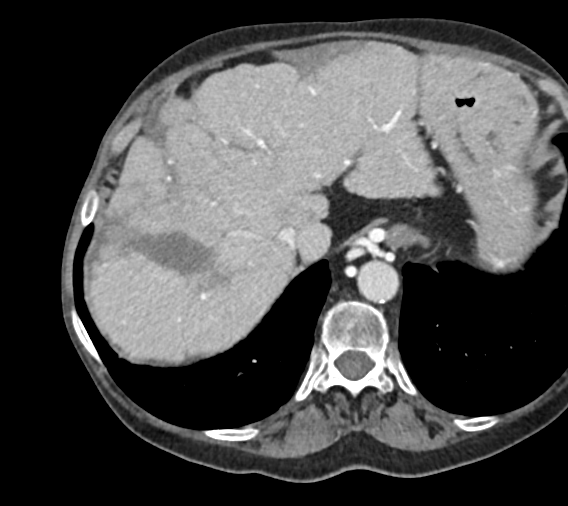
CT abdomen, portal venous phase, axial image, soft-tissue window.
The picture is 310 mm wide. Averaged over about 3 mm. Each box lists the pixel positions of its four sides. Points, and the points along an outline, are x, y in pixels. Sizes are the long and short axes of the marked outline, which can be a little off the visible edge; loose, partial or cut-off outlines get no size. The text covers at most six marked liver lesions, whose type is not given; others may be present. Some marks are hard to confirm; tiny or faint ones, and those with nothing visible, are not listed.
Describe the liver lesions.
Hypoattenuating mass in the right lobe.
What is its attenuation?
It is hypoattenuating to the liver parenchyma by about 75 HU (40 versus 115 HU). It is well defined.
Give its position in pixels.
It lies at (176, 251).